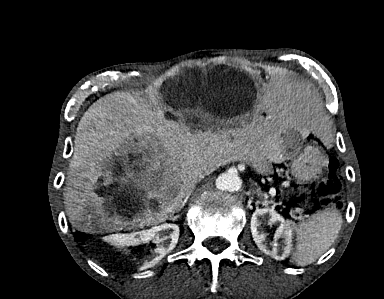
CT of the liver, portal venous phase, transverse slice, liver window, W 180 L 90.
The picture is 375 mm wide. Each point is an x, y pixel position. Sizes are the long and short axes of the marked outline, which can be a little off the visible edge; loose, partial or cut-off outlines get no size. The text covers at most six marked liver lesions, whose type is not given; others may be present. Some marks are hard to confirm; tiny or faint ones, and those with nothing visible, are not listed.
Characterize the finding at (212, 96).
Poorly enhancing, hypoattenuating lesion mostly in the left hepatic lobe, about 98 by 72 mm. It is hypoattenuating to the liver parenchyma by about 60 HU (35 versus 95 HU).
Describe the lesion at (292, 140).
Hypoattenuating lesion in the left hepatic lobe. It is larger on the slices above. It measures about 70 HU against about 95 HU in the liver around it.
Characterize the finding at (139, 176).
Hypoattenuating mass lesion mainly in the right lobe, about 92 by 80 mm. Its attenuation is about 65 HU; the adjacent liver is about 95 HU. It is partially enhancing, ranging from about 25 to 90 HU.